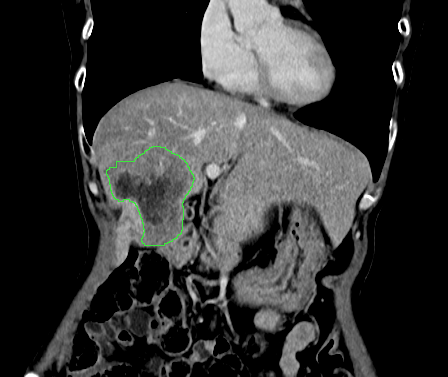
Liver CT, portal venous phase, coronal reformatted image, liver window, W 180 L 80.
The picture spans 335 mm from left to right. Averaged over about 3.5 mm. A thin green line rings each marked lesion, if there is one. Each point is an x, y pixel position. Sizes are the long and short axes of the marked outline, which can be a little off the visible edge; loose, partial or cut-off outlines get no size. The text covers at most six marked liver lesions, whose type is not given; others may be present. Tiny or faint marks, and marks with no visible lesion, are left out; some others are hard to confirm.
Findings: Lobulated hypoattenuating mass in the liver, about 74 x 64 mm overall. It is hypoattenuating to the liver parenchyma by about 20 HU (60 versus 80 HU). It enhances only in part, measuring from about 25 to 80 HU. It could be a cluster of lesions or two adjacent lesions that have merged.
IMPRESSION: Lobulated hypoattenuating mass, 7.4 cm, in the liver.